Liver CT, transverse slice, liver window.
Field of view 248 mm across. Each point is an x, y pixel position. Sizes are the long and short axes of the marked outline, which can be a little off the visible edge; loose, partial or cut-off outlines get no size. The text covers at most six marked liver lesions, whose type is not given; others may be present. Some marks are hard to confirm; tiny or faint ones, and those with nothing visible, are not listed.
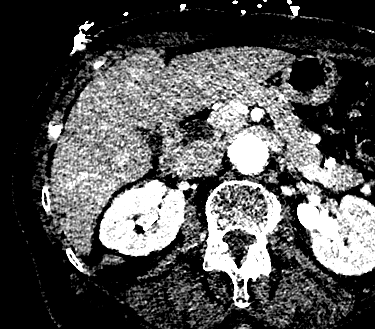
Hypoattenuating lesion in the right liver lobe. It is larger on the slices above. Position: (62, 216).